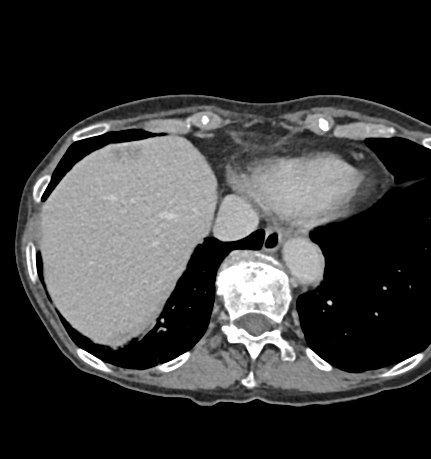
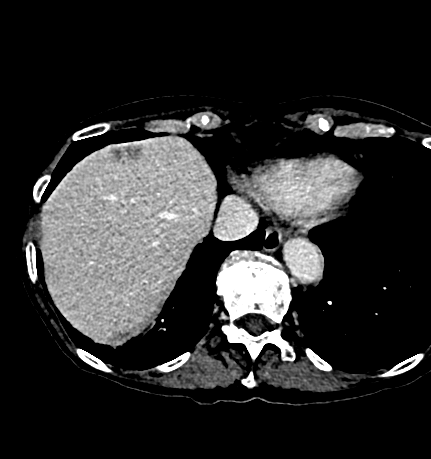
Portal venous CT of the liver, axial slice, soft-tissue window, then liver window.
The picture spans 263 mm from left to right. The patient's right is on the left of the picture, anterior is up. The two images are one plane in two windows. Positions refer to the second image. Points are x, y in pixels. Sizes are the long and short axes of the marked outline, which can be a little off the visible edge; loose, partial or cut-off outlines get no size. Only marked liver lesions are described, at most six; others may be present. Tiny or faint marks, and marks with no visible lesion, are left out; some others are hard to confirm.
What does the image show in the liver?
This slice shows a hypoattenuating lesion in the right hepatic lobe. It is larger on the slices below.
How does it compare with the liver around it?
It is hypoattenuating to the liver parenchyma by about 35 HU (75 versus 110 HU).
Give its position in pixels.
Location on the image: (132, 152).